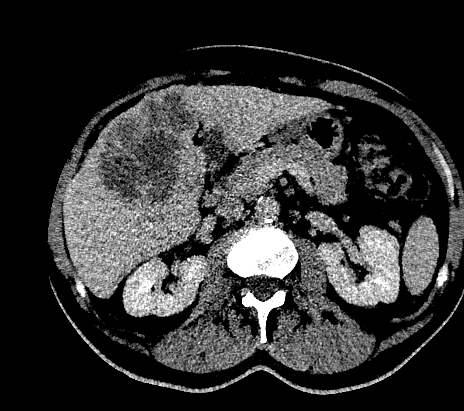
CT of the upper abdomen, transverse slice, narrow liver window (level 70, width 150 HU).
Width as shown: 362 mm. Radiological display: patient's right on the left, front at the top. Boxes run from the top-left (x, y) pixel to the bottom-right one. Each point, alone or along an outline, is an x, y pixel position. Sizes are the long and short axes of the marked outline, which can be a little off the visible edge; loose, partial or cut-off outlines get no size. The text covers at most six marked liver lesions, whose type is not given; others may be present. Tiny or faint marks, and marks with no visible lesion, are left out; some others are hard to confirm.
There is a hypoattenuating lesion mostly in the right hepatic lobe, measuring about 94 by 66 mm. Its attenuation is about 40 HU; the adjacent liver is about 75 HU. Location on the image: (98, 94) to (195, 203).